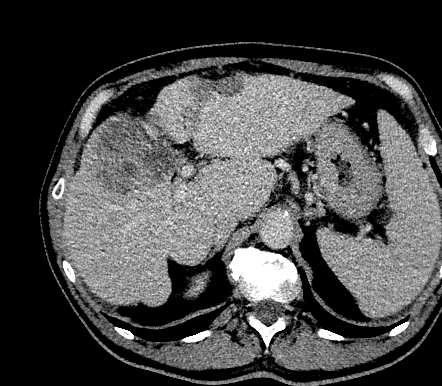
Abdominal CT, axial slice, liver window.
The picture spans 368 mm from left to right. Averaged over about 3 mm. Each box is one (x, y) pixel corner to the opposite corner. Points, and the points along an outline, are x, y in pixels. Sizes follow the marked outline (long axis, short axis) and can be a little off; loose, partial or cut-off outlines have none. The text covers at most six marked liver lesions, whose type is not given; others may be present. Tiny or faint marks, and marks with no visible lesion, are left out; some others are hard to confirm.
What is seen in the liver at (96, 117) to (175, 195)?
Hypoattenuating lesion mostly in the right hepatic lobe, about 7.0 x 6.7 cm. It is hypoattenuating to the liver parenchyma by about 30 HU (45 versus 75 HU).
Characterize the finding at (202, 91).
Large hypoattenuating mass mainly in the left lobe, subcapsular. It measures about 55 HU against about 90 HU in the liver around it. It could be a cluster of lesions or two adjacent lesions that have merged.